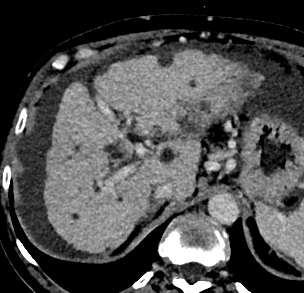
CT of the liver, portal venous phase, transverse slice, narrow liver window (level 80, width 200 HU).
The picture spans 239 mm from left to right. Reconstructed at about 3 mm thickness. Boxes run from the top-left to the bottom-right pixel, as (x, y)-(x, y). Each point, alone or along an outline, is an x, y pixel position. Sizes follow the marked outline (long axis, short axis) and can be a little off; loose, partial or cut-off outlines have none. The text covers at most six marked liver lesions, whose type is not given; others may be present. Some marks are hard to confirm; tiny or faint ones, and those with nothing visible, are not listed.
FINDINGS: This slice shows at least six marked areas, which belong to at least five liver lesions. (1a) Poorly enhancing, hypoattenuating part in the left liver lobe, at (190, 125). (2) Rounded hypoattenuating lesion, 14 by 13 mm, in the left lobe, outline (160, 50) (167, 50) (172, 54) (172, 62) (169, 65) (161, 66) (158, 63) (157, 54). (1b) Rounded hypoattenuating part, 12 by 11 mm, in the liver, outline (165, 148) (171, 149) (174, 154) (174, 157) (169, 162) (164, 162) (160, 159) (161, 152). (3) 6 mm hypoattenuating focal lesion in the left lobe, within (189, 80)-(195, 87). (4) 5 mm hypoattenuating focal lesion in the right lobe, posteriorly, outline (73, 214) (77, 214) (77, 218) (73, 218). (5) 4 mm hypoattenuating lesion in the right hepatic lobe, toward the back, within (117, 197)-(122, 201). At this size, lesions 3, 4 and 5 are too small to characterize. Part 1a is hypoattenuating to the liver parenchyma by about 30 HU (55 versus 85 HU).
Impression: Multiple liver lesions in both lobes. All are hypoattenuating to the liver.